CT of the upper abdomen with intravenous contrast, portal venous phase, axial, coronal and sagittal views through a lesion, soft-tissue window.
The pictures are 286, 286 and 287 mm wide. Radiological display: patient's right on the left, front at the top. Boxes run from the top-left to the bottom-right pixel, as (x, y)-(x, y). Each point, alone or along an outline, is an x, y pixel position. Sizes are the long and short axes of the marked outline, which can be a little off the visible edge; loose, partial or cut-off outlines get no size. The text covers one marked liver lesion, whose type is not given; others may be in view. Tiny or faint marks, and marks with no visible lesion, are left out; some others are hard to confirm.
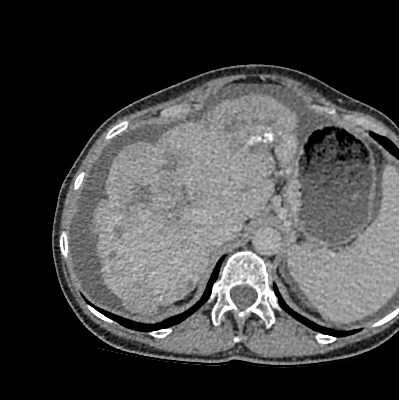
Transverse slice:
There is a hypoattenuating focal lesion in the left lobe. It is hypoattenuating to the liver parenchyma by about 25 HU (60 versus 85 HU). It is partially enhancing, ranging from about 30 to 90 HU. Position: (232, 127).
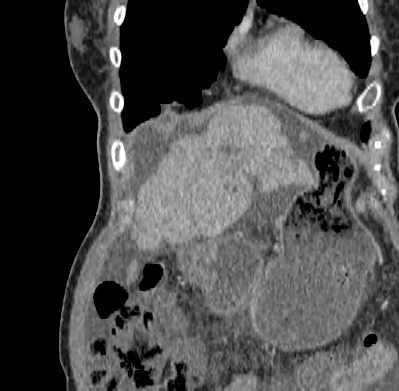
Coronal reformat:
It lies at (234, 160).
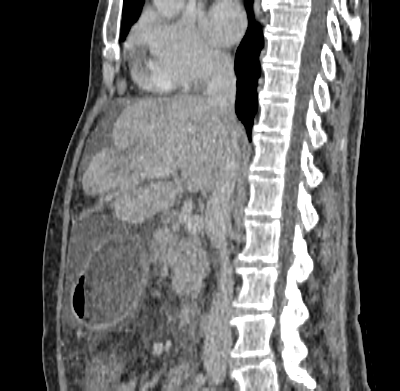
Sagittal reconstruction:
It lies at (124, 162).
Summary: Hypoattenuating focal lesion in the left lobe.